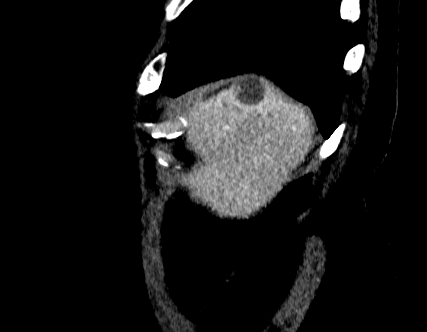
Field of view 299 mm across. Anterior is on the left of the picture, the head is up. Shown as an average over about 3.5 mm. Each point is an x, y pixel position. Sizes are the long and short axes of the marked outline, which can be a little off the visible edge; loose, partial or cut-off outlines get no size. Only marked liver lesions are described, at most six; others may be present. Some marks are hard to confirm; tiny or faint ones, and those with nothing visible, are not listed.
CT abdomen, portal venous phase, sagittal reformat, narrow liver window (level 100, width 180 HU).
- Findings: Rounded hypoattenuating, poorly enhancing lesion in the right liver lobe, about 22 by 21 mm.
- Appearance: It is hypoattenuating to the liver parenchyma by about 65 HU (55 versus 120 HU).
- Impression: Rounded hypoattenuating, poorly enhancing lesion in the right liver lobe, 2.2 cm on this plane.